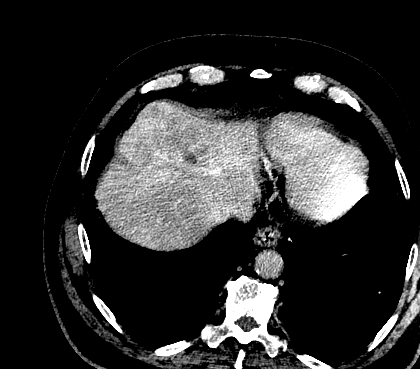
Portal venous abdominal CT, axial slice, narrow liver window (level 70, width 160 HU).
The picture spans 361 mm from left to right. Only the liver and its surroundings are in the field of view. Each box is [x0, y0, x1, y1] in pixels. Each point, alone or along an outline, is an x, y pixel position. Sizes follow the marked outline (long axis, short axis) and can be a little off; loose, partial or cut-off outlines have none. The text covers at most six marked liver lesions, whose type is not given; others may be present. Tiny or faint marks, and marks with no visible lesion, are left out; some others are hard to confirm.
Findings: This slice shows a hypoattenuating lesion in the liver. This slice passes near its lower end. Its attenuation is about 75 HU; the adjacent liver is about 95 HU. Its outline is notched, as when neighboring lesions touch. Position: (181, 141).
Summary: Hypoattenuating lesion in the liver on this slice.